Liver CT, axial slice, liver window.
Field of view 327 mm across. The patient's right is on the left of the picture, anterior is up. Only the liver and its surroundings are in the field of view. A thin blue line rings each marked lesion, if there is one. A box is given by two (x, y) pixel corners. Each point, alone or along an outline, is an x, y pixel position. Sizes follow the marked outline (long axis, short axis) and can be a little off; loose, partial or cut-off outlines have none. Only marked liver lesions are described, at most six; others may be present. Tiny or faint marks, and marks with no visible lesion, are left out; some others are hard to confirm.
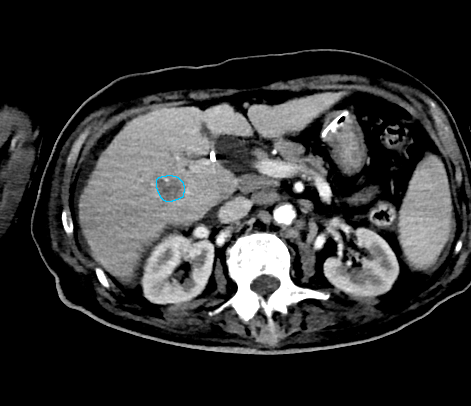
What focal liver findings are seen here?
Round hypoattenuating lesion in the right liver lobe, about 2.0 x 1.7 cm.
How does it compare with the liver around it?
It is hypoattenuating to the liver parenchyma by about 30 HU (50 versus 80 HU).